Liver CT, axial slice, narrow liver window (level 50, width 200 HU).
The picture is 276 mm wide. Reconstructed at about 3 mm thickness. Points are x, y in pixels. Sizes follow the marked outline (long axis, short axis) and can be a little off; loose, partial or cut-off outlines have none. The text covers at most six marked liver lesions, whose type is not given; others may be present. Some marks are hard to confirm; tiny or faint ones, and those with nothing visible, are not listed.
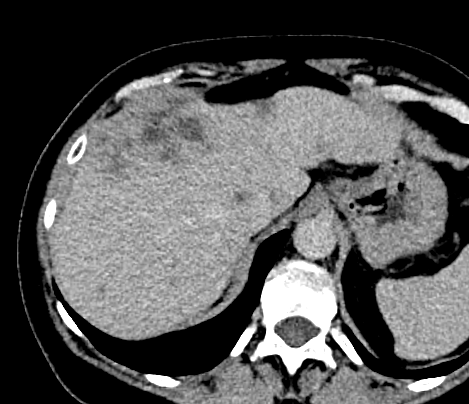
FINDINGS: Three focal liver lesions are marked on this slice. (1) Large hypoattenuating mass lesion, mostly in the right hepatic lobe, at (165, 133). It is larger on the slices below. (2) Ovoid hypoattenuating focal lesion, 13 by 9 mm, in the left liver lobe, subcapsular, at (263, 108). (3) 8 mm hypoattenuating lesion in the liver, at (241, 198). Lesion 3 is too small to characterize. Lesion 1 measures about 50 HU against about 70 HU in the liver around it. Its attenuation is heterogeneous, from about 20 to 75 HU. It may consist of adjoining lesions.
IMPRESSION: Three liver lesions in both lobes on this slice. All are hypoattenuating to the liver.